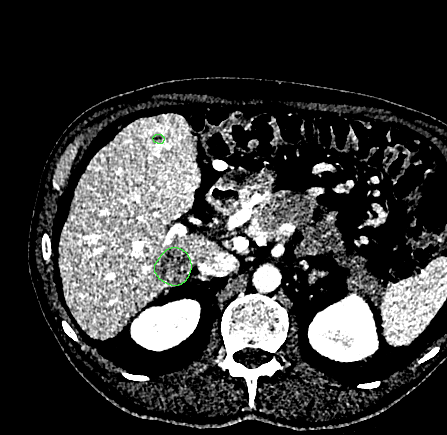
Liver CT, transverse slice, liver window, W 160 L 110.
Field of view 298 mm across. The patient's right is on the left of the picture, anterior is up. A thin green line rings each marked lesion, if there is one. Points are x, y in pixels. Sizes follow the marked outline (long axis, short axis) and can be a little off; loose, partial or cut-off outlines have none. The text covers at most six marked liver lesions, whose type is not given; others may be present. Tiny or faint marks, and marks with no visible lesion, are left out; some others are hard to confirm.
FINDINGS: Two marked liver lesions are seen on this slice. (1) Hypoattenuating lesion, 25 by 24 mm, in the right liver lobe, subcapsular, at (173, 267). (2) Hypoattenuating lesion, 7 by 5 mm, in the liver, at (158, 138). Lesion 2 is too small to characterize. Lesion 1 is hypoattenuating to the liver parenchyma by about 45 HU (95 versus 140 HU). Its attenuation is heterogeneous, from about 50 to 135 HU.
IMPRESSION: Multiple liver lesions, up to 2.5 cm here.